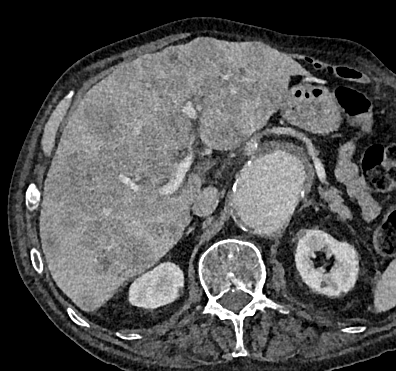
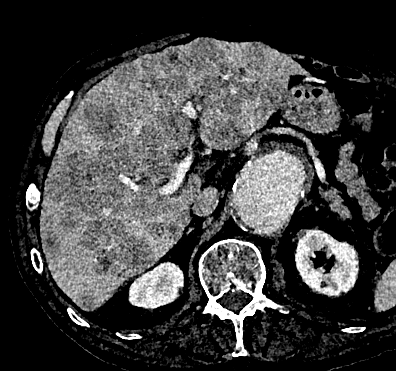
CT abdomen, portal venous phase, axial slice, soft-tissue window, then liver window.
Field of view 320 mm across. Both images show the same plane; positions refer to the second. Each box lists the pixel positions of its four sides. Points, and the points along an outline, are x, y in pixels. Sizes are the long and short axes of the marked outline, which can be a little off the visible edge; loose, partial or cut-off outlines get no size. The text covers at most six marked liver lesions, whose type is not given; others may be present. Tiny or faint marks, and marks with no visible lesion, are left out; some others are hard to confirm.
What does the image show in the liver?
One marked liver lesion appears as at least eight separate parts on this slice. (1a) Large hypoattenuating part in the right liver lobe, at (115, 251). (1b) Large hypoattenuating part, mostly in the left hepatic lobe, at (223, 83). (1c) Lobulated hypoattenuating part mostly in the right hepatic lobe, 52 by 35 mm overall, within left=84, top=97, right=145, bottom=140. (1d) Slightly hypoattenuating part, mainly in the right lobe, at (163, 218). (1e) Oval hypoattenuating part, 26 by 19 mm, in the left liver lobe, within left=209, top=122, right=241, bottom=144. (1f) 19 by 16 mm faintly hypoattenuating part in the liver, within left=142, top=128, right=161, bottom=151.
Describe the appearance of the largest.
Part 1a is hypoattenuating to the liver parenchyma by about 20 HU (70 versus 90 HU). It may consist of adjoining lesions.